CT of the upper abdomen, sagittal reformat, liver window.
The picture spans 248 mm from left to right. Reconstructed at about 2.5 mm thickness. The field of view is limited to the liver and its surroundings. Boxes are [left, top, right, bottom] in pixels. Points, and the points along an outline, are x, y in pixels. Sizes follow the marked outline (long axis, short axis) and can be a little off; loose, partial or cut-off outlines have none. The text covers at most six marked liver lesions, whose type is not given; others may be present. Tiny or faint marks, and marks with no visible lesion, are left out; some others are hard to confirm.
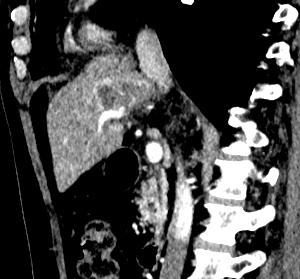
A lobulated hypoattenuating lesion is seen in the liver. It measures about 60 HU against about 80 HU in the liver around it. It is heterogeneous, ranging from about 25 to 95 HU. It may consist of adjoining lesions. It lies at (128, 98).